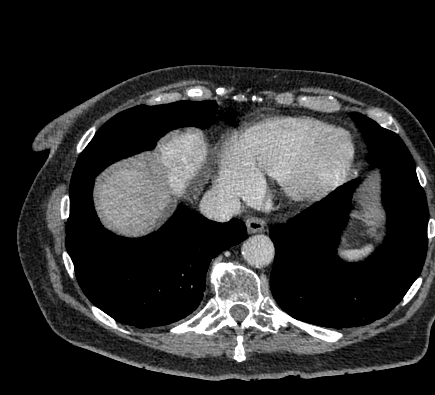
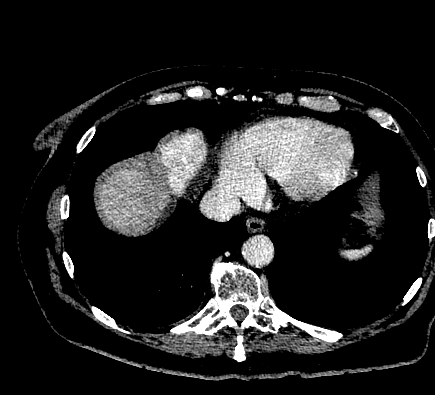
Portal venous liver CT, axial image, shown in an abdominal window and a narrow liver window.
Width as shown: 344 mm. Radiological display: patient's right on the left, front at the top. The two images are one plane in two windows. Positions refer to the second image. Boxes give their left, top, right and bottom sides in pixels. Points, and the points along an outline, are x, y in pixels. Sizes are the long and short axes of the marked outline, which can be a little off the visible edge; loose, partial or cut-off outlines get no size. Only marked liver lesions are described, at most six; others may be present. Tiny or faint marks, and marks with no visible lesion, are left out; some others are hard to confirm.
Description: Oval hyperattenuating lesion in the liver. This slice passes near its upper end. Its attenuation is about 125 HU; the adjacent liver is about 90 HU. Position: (185, 153).
Impression: Oval hyperattenuating lesion in the liver on this slice.